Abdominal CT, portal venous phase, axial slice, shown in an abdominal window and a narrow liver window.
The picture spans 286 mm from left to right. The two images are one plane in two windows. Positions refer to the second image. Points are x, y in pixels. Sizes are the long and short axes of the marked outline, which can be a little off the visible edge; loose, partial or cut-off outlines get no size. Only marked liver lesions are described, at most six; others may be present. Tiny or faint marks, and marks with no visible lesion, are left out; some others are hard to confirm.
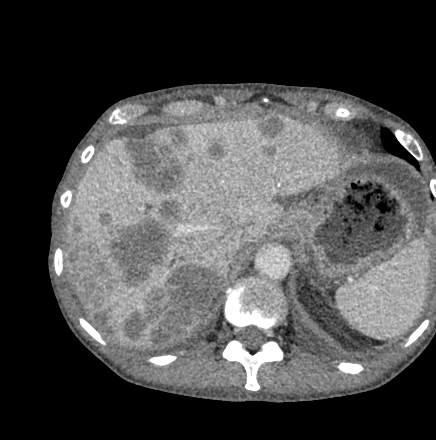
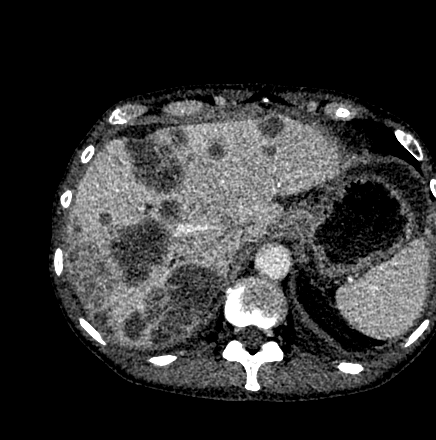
{"findings": "This slice shows at least eight marked areas, which belong to at least three liver lesions. (1a) 74 by 40 mm hypoattenuating part mainly in the right lobe, at (191, 295). (1b) Hypoattenuating, poorly enhancing part, 64 by 40 mm overall, mainly in the right lobe, at (134, 251). (1c) Hypoattenuating part in the liver, at (155, 156). (2) Hypoattenuating lesion in the left hepatic lobe, at (271, 121). (1d) 12 by 10 mm hypoattenuating, poorly enhancing part in the right lobe, toward the back, at (100, 319). (1e) 12 by 11 mm hypoattenuating, poorly enhancing part in the left liver lobe, at (215, 150).", "appearance": "Part 1a measures about 55 HU against about 110 HU in the liver around it. It is partially enhancing, ranging from about 30 to 90 HU.", "impression": "Multiple liver lesions in both lobes. All are hypoattenuating to the liver."}